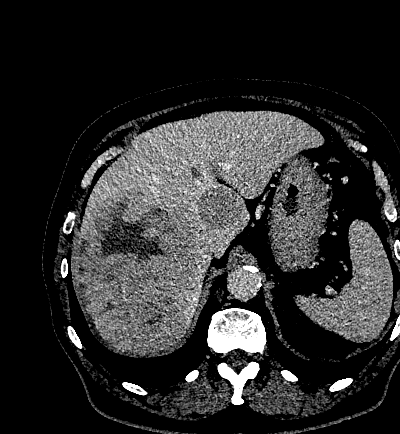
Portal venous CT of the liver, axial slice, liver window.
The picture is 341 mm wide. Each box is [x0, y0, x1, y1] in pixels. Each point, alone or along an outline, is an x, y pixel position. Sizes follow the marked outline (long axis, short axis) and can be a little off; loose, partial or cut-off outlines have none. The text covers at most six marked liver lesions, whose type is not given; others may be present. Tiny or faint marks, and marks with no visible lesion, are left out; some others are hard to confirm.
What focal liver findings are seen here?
This slice shows at least three marked liver lesions. (1) Large slightly hypoattenuating mass lesion mainly in the right lobe, at (136, 277). (2) Hypoattenuating mass, 40 x 35 mm, mostly in the left hepatic lobe, within [199, 187, 242, 226]. (3) 8 x 6 mm hypoattenuating lesion in the left liver lobe, within [192, 168, 199, 177].
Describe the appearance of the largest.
Lesion 1 is hypoattenuating to the liver parenchyma by about 15 HU (75 versus 90 HU). It enhances only in part, measuring from about 25 to 100 HU.